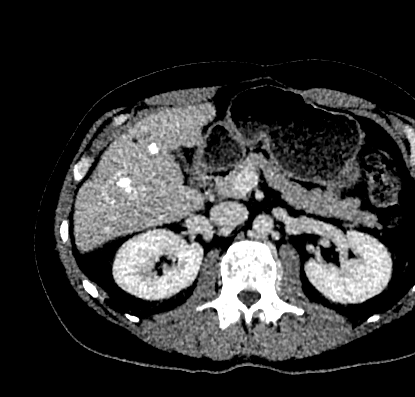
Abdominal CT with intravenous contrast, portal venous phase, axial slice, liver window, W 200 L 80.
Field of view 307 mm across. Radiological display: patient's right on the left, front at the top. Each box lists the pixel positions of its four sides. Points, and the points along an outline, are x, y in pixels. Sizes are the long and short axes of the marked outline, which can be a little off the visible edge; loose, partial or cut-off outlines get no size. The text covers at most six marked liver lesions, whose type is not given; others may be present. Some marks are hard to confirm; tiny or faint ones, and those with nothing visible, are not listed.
On this image: Three focal liver lesions are marked on this slice. (1) Markedly hyperattenuating lesion, in the right lobe, at (124, 182). (2) Hypoattenuating lesion, 0.4 cm, in the right lobe, anteriorly, within left=132, top=138, right=137, bottom=142. (3) Hyperattenuating focal lesion, in the liver, at (153, 148). Lesion 2 is too small to characterize.
IMPRESSION: Three liver lesions on this slice.